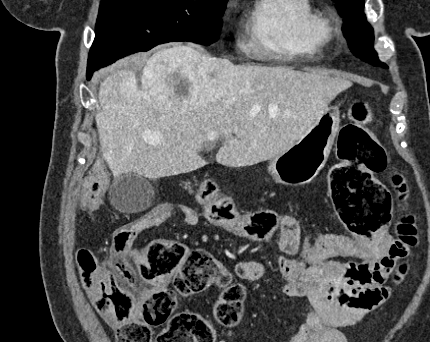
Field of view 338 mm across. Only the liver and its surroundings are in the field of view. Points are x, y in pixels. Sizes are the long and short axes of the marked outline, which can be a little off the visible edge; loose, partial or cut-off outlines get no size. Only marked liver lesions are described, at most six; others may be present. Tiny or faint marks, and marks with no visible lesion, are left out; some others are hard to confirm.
CT of the liver, portal venous phase, coronal reconstruction, abdominal window (level 40, width 400 HU).
Large mass lesion with heterogeneous contrast enhancement mostly in the left hepatic lobe. It ranges from about 45 to 155 HU. Location on the image: (176, 75).